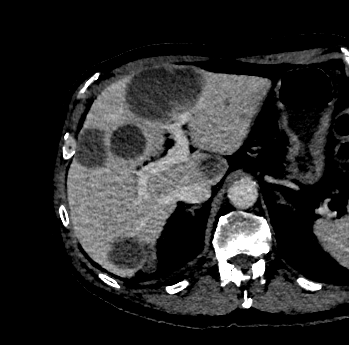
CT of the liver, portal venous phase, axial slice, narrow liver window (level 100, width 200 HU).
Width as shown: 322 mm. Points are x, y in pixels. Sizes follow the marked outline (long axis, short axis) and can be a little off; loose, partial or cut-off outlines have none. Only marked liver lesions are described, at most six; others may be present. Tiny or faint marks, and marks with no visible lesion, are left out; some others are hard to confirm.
{"findings": "This slice shows at least four marked liver lesions. (1) Oval hypoattenuating, poorly enhancing lesion, 7.5 x 5.7 cm, in the liver, at (157, 93). (2) Lobulated hypoattenuating, poorly enhancing lesion, 6.7 x 3.8 cm overall, in the right hepatic lobe, at (128, 142). (3) Oval poorly enhancing, hypoattenuating mass lesion, 4.5 x 3.2 cm, in the right lobe, posteriorly, at (126, 253). (4) 2.5 x 2.2 cm poorly enhancing, hypoattenuating lesion in the liver, at (211, 167).", "appearance": "Lesion 1 is hypoattenuating to the liver parenchyma by about 65 HU (40 versus 105 HU).", "impression": "Multiple liver lesions in both lobes, up to 7.5 cm here. All are hypoattenuating to the liver."}